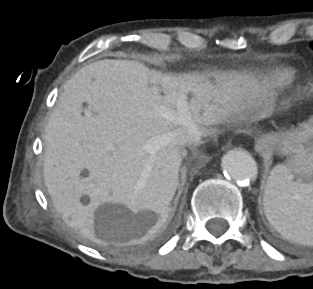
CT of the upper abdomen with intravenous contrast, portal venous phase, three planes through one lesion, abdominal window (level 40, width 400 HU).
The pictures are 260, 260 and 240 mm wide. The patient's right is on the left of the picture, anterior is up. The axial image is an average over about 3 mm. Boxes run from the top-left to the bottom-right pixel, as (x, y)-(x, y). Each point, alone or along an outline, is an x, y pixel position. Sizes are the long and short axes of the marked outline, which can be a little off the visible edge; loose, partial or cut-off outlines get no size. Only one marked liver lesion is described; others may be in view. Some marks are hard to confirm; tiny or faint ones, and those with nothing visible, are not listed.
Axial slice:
This slice shows a hypoattenuating lesion in the right hepatic lobe, toward the back, about 55 x 34 mm. It measures about 25 HU against about 100 HU in the liver around it. It is well defined. Position: (94, 203)-(158, 242).
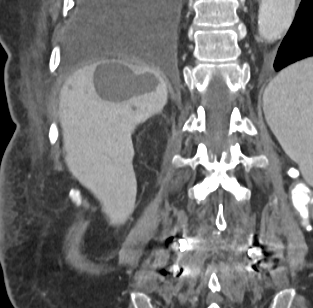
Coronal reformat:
54 x 34 mm. Location on the image: (94, 61)-(158, 103).
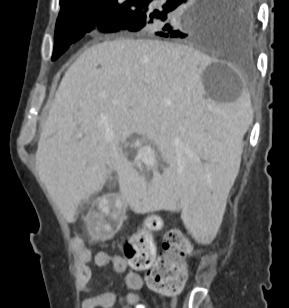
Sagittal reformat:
37 x 32 mm. Its bounding box is (202, 61)-(242, 103).
IMPRESSION: The lesion is 5.5 x 3.4 x 3.5 cm in extent (transverse x anteroposterior x craniocaudal), about 28 mL.